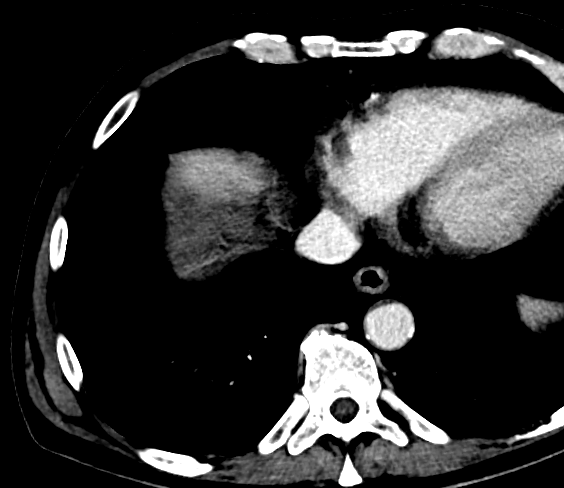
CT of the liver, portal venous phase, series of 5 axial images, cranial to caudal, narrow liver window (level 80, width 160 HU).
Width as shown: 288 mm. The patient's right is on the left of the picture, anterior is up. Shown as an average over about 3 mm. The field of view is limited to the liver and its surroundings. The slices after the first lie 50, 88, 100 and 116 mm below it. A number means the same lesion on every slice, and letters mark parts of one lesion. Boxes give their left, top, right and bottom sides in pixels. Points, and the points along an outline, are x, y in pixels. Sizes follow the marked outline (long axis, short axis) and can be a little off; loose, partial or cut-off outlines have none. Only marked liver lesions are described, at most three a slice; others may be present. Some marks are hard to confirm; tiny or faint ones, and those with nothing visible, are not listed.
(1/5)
(1) This slice shows a lesion mainly in the right lobe. Position: (209, 238).
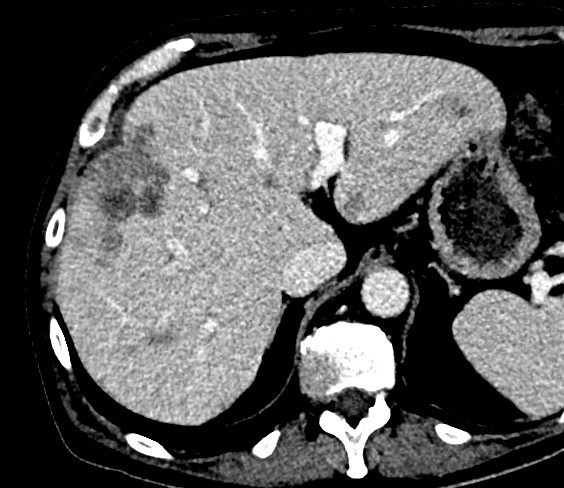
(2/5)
This slice shows at least five marked liver lesions. (2) Large hypoattenuating lesion, in the right lobe, at (132, 160). This slice passes near its upper end. (3) Hypoattenuating lesion, in the liver, at (355, 203). This slice passes near its lower end. (4) Hypoattenuating lesion, 14 x 8 mm, in the left liver lobe, within left=445, top=97, right=469, bottom=117. Lesion 2 is hypoattenuating to the liver parenchyma by about 35 HU (70 versus 105 HU). It may consist of adjoining lesions.
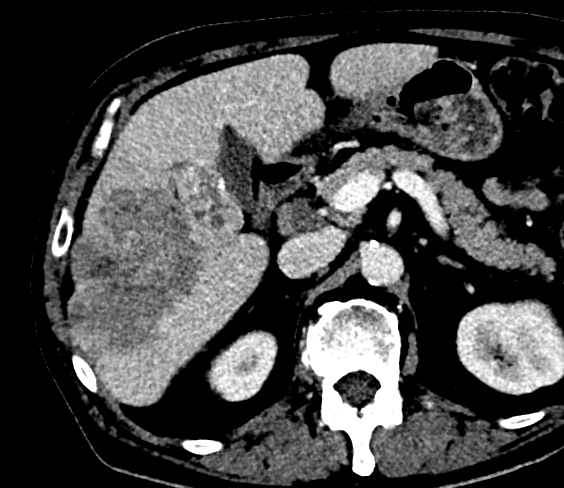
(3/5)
(2) A hypoattenuating lesion is seen in the right lobe; it measures about 107 x 64 mm on this slice. It is hypoattenuating to the liver parenchyma by about 25 HU (75 versus 100 HU). Position: left=69, top=161, right=237, bottom=350.
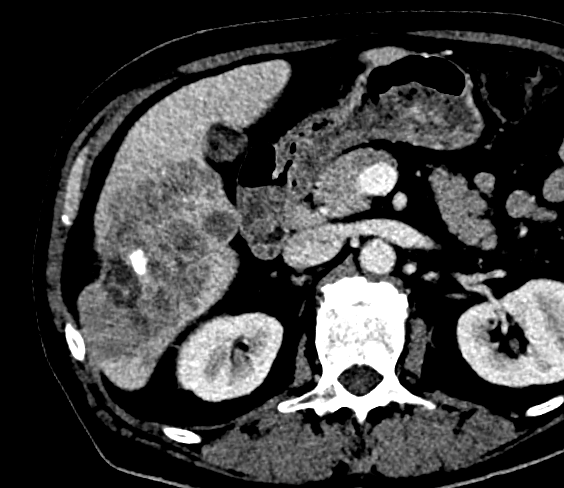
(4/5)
(2) Hypoattenuating lesion in the right hepatic lobe, subcapsular, about 112 x 63 mm. Its attenuation is about 70 HU; the adjacent liver is about 100 HU. It is heterogeneous, ranging from about 35 to 100 HU. Location on the image: left=79, top=161, right=236, bottom=364.
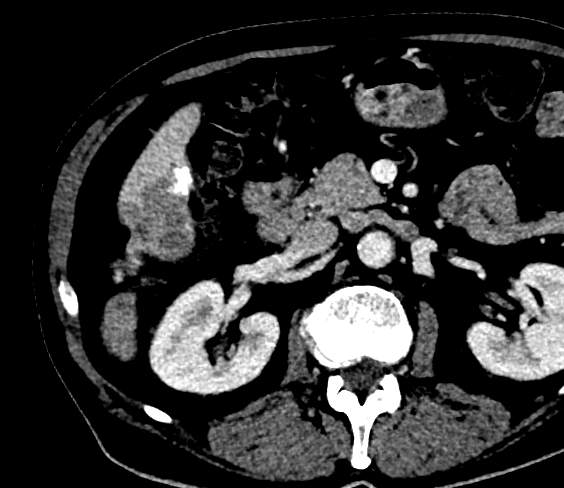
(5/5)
This slice shows two marked areas that join into one lesion outside it. (2a) Part in the right hepatic lobe, subcapsular, at (158, 216). This slice passes near its lower end. (2b) Part, in the right lobe, at (120, 313). It is larger on the slices above.
Impression: These slices show five marked liver lesions in both lobes.